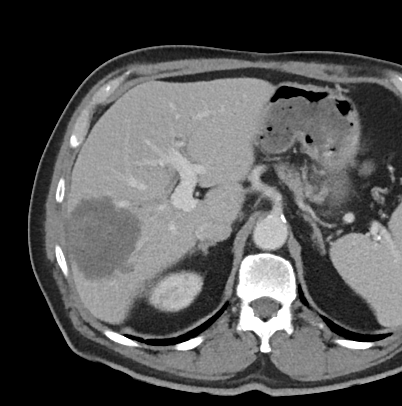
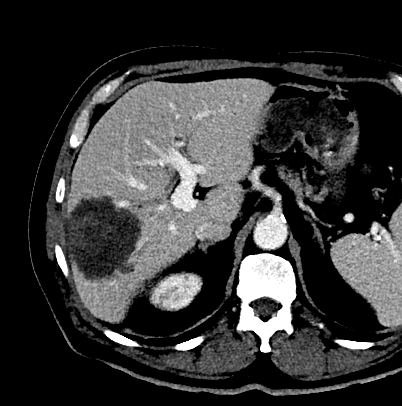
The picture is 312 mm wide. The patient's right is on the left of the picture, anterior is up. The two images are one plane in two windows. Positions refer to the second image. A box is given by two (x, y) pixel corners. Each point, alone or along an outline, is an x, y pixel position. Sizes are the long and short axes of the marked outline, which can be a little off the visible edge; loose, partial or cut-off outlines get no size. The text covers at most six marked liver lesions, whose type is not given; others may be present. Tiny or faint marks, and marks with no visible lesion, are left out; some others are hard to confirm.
Portal venous abdominal CT, axial slice, shown in an abdominal window and a narrow liver window.
- Findings: A hypoattenuating lesion is seen in the right hepatic lobe; it measures about 6.8 x 6.1 cm on this slice.
- Appearance: It measures about 25 HU against about 90 HU in the liver around it.
- Position: It lies within (63, 196)-(140, 279).
- Impression: Hypoattenuating lesion in the right hepatic lobe, 6.8 cm on this slice.